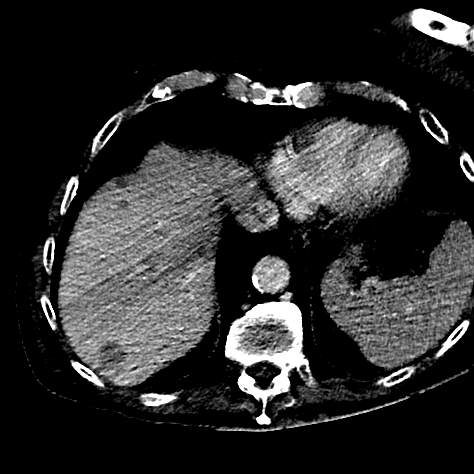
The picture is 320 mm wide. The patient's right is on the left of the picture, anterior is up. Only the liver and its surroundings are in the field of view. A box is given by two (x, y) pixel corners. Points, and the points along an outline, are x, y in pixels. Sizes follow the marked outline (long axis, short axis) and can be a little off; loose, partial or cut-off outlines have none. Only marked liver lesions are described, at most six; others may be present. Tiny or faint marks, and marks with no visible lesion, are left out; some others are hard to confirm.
Portal venous abdominal CT, axial image, liver window, W 160 L 110.
Findings: Two marked liver lesions are seen on this slice. (1) Rounded hypoattenuating focal lesion, 20 x 17 mm, in the right hepatic lobe, toward the back, outline (108, 342) (117, 344) (124, 352) (124, 356) (122, 360) (112, 369) (104, 370) (100, 366) (99, 351) (101, 347). (2) 6 mm hypoattenuating focal lesion in the right lobe, within (119, 201)-(126, 207). At this size, lesion 2 is too small to characterize. Lesion 1's attenuation is about 85 HU; the adjacent liver is about 120 HU.
IMPRESSION: Two liver lesions in the right lobe, the largest 2.0 cm on this slice.